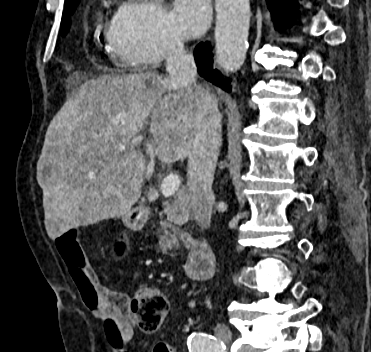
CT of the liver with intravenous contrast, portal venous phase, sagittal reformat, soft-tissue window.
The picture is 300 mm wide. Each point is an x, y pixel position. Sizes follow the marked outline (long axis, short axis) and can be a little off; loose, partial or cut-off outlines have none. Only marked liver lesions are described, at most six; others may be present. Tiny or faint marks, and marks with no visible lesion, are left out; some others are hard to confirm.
FINDINGS: One marked liver lesion appears as two separate parts on this plane. (1a) Large hypoattenuating part, mainly in the left lobe, at (67, 163). (1b) Hypoattenuating part in the left lobe, at (55, 222). Part 1a is hypoattenuating to the liver parenchyma by about 20 HU (70 versus 90 HU). Its outline is notched, as when neighboring lesions touch.